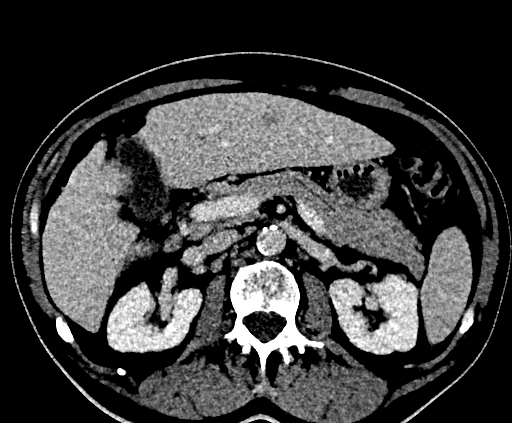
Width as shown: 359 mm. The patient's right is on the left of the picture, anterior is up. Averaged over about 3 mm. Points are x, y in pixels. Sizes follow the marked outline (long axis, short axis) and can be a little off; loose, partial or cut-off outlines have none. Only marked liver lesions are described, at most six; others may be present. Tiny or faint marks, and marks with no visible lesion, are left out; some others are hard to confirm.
Portal venous abdominal CT, axial image, liver window, W 150 L 80.
There is a hypoattenuating focal lesion in the left liver lobe. This slice passes near its upper end. It lies at (270, 118).